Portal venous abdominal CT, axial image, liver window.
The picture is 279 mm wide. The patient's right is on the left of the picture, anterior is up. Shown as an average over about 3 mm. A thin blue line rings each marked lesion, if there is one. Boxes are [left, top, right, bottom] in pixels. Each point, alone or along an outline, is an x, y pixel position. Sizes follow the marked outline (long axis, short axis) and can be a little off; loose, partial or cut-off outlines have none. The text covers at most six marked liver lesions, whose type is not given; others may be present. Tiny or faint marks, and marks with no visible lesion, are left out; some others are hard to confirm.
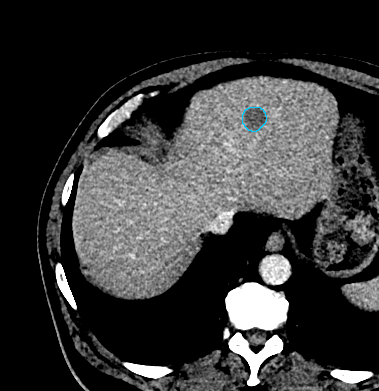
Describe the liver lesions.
There is a rounded hypoattenuating, poorly enhancing lesion in the left lobe, measuring about 18 by 16 mm.
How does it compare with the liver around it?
Its attenuation is about 45 HU; the adjacent liver is about 85 HU.